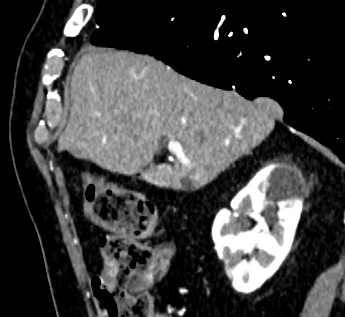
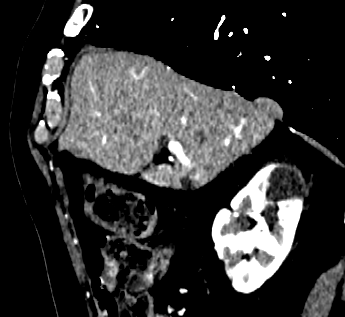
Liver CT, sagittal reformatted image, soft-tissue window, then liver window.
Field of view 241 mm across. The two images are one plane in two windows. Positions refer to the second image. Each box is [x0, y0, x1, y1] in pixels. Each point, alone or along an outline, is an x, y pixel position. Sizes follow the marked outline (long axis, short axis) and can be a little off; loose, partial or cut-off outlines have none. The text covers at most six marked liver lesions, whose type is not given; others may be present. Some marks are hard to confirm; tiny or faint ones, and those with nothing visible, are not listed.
On this image: There is an oval hypoattenuating lesion in the right hepatic lobe, measuring about 11 by 8 mm. Its attenuation is about 10 HU; the adjacent liver is about 100 HU. Its edge follows 181,178 189,178 192,180 193,188 190,190 183,188 180,181.
Impression: Oval hypoattenuating lesion in the right hepatic lobe, 1.1 cm on this plane.